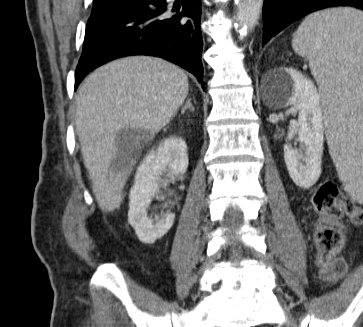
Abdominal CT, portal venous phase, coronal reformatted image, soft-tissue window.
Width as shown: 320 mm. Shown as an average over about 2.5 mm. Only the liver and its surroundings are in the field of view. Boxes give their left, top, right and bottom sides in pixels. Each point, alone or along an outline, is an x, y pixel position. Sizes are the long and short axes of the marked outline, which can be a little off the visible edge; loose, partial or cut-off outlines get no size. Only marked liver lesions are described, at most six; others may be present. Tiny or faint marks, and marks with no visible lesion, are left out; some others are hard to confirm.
Description: Lobulated hypoattenuating lesion in the right liver lobe, abutting the liver capsule, about 50 by 28 mm overall. Its attenuation is about 30 HU; the adjacent liver is about 95 HU. It could be a cluster of lesions or two adjacent lesions that have merged. Its edge follows (125, 127) (141, 127) (149, 129) (152, 136) (151, 139) (141, 140) (140, 157) (134, 163) (128, 172) (125, 174) (114, 174) (109, 168) (109, 166) (110, 161) (116, 151) (115, 143) (116, 134) (120, 129).
Impression: Lobulated hypoattenuating lesion, 5.0 cm, in the right liver lobe.